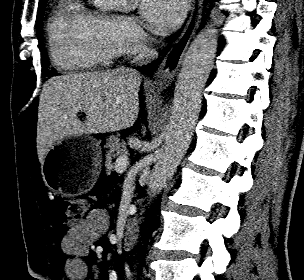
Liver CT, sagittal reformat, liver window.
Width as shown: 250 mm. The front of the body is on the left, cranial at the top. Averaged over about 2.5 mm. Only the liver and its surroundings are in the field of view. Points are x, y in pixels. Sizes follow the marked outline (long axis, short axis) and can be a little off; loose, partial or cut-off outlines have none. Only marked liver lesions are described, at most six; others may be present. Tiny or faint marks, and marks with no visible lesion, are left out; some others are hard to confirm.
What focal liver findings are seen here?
This plane shows a hypoattenuating focal lesion in the left hepatic lobe, about 10 x 8 mm.
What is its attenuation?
Its attenuation is about 10 HU; the adjacent liver is about 105 HU. It is well circumscribed.
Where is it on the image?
Location on the image: (81, 116).